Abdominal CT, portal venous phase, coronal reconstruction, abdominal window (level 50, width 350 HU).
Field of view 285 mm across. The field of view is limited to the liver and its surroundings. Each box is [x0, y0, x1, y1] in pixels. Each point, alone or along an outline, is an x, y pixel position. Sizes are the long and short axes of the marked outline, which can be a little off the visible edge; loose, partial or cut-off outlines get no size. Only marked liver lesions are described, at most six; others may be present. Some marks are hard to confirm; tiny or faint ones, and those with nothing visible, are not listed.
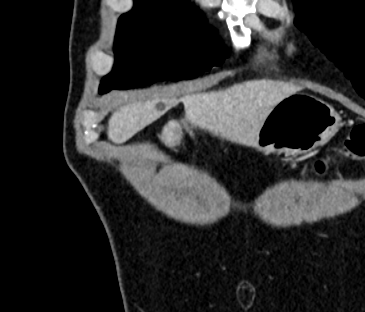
FINDINGS: Hypoattenuating lesion in the liver, about 0.9 cm. It is too small to characterize. It lies within [155, 101, 165, 110].
Conclusion: Hypoattenuating lesion in the liver, 9 mm on this plane.